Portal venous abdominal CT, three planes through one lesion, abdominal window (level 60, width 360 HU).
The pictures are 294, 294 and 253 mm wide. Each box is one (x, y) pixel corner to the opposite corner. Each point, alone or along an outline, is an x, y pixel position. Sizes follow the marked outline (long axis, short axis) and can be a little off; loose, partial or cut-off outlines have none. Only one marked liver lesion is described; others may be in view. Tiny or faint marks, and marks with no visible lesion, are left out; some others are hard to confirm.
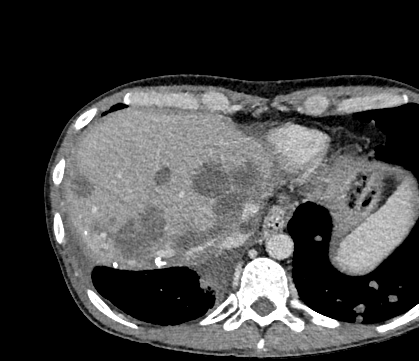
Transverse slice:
There is a rounded hypoattenuating, poorly enhancing lesion in the right liver lobe, measuring about 1.8 x 1.6 cm. It measures about 40 HU against about 95 HU in the liver around it. Outline: 77,174 84,175 92,185 92,192 88,197 77,197 71,191 70,181.
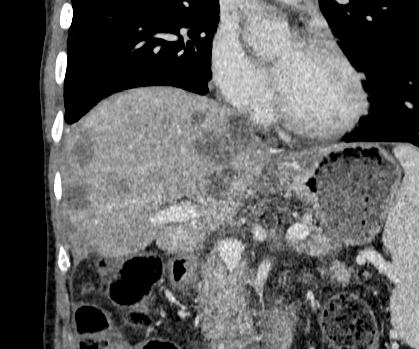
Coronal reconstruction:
2.6 x 1.8 cm. Its outline runs through 82,130 87,130 91,134 91,143 94,155 91,162 85,166 80,166 79,164 75,163 70,156 71,147 77,139 78,134.
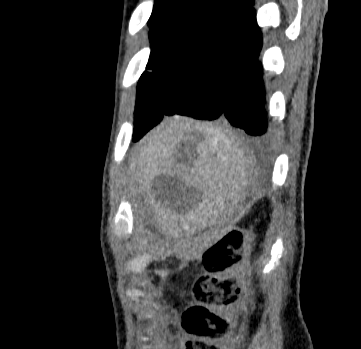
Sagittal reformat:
3.0 x 1.9 cm. Its edge follows 192,130 202,131 204,134 204,139 198,144 198,157 196,162 192,166 180,166 173,160 173,150 178,141 182,140 189,131.
IMPRESSION: The lesion spans 18 mm transverse, 25 mm anteroposterior and 27 mm craniocaudal, volume about 4.7 mL.